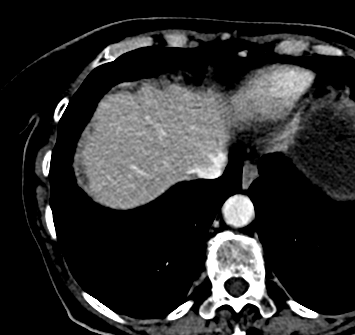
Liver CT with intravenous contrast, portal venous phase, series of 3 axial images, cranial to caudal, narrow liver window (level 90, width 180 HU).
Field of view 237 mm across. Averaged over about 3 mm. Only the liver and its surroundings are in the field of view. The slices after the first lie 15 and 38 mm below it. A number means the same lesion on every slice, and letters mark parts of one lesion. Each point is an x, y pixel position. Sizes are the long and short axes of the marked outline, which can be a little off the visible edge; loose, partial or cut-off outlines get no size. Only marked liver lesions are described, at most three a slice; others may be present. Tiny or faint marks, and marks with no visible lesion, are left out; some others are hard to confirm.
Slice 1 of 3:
No liver lesion is outlined on this slice. The liver measures about 100 HU.
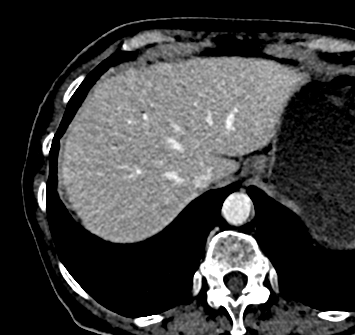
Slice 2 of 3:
No liver lesion is outlined on this slice. Liver attenuation is about 105 HU.
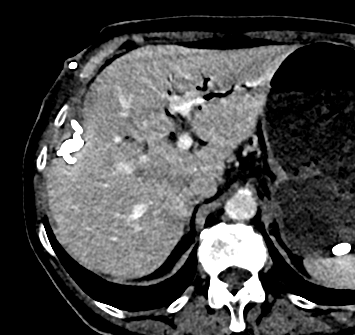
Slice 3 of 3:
(1) Markedly hyperattenuating lesion in the right liver lobe, about 3.0 x 1.4 cm overall. It may consist of adjoining lesions. It contains markedly hyperattenuating material (over 1000 HU).
Impression: One marked liver lesion is seen on these slices in the right lobe.